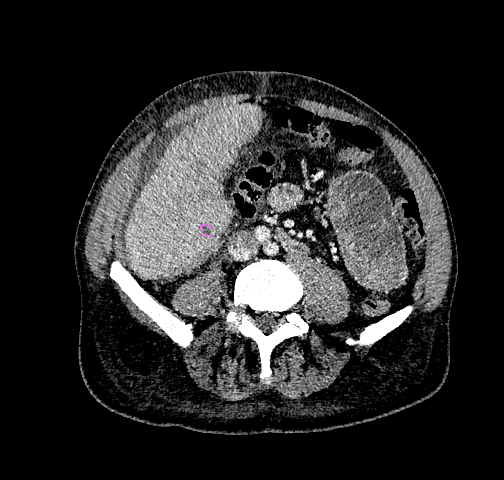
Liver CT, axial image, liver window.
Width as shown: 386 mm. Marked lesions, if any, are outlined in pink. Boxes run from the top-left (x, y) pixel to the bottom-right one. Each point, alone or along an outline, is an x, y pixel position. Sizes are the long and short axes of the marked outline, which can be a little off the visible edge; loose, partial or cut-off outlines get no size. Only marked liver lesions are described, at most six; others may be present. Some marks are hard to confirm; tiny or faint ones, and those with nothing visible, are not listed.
Description: A hypoattenuating lesion is seen in the liver; it measures about 9 x 7 mm on this slice.
Summary: Hypoattenuating lesion in the liver, up to 9 mm here.